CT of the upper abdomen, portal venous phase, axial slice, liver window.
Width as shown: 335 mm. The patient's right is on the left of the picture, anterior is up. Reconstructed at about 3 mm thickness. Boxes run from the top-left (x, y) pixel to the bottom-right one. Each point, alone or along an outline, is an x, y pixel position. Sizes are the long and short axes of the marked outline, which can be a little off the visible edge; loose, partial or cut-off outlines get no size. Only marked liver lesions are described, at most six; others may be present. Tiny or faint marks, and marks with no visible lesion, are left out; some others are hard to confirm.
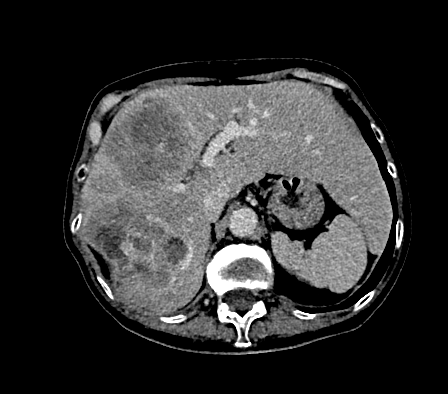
This slice shows two marked liver lesions. (1) Large lesion with heterogeneous enhancement in the right liver lobe, at (144, 250). (2) Faintly hypoattenuating lesion, 7.0 x 5.8 cm, in the liver, within (113, 98) to (190, 190). Lesion 1 is partially enhancing, ranging from about 35 to 90 HU.